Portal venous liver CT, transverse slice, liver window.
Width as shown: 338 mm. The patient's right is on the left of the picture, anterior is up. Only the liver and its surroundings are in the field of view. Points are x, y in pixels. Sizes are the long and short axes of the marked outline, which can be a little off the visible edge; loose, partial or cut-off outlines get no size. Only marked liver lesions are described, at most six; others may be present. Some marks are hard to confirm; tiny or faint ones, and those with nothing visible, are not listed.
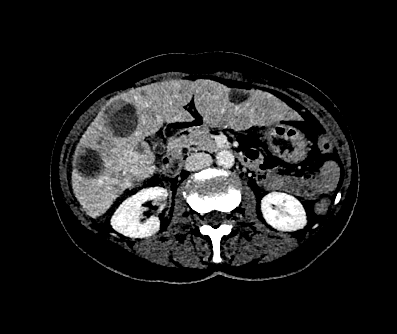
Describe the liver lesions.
There are four marked areas on this slice; they are parts of three liver lesions. (1a) 33 by 30 mm round poorly enhancing, hypoattenuating part in the right liver lobe, anteriorly, at (121, 118). (2) 27 by 24 mm rounded hypoattenuating, poorly enhancing lesion in the right hepatic lobe, at (89, 163). (3) 18 by 13 mm hypoattenuating focal lesion in the left lobe, subcapsular, at (237, 96). (1b) Hypoattenuating part in the right hepatic lobe, at (141, 148).
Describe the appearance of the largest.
Part 1a is hypoattenuating to the liver parenchyma by about 55 HU (45 versus 100 HU).